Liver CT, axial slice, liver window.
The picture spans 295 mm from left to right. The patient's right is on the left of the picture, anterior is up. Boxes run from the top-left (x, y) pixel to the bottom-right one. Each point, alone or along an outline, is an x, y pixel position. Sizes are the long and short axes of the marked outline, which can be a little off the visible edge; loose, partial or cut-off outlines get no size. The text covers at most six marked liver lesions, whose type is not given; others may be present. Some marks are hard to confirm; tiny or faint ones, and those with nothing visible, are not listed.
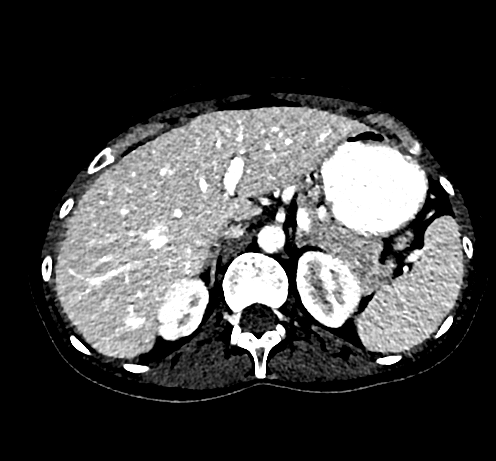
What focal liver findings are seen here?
No liver lesion is outlined on this slice. Liver attenuation is about 155 HU.